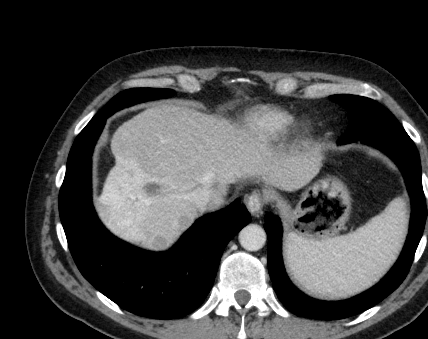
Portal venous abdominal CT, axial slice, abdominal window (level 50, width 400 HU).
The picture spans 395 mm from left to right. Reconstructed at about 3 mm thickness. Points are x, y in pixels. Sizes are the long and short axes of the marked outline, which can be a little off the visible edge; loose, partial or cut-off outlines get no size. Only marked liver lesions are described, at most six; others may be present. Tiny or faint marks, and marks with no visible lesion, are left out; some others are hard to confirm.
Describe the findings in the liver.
Three marked liver lesions are seen on this slice. (1) 16 x 13 mm hypoattenuating, poorly enhancing lesion in the right lobe, at (151, 189). (2) Rounded hypoattenuating lesion, 13 x 11 mm, in the right lobe, posteriorly, at (159, 241). (3) 12 x 11 mm rounded hypoattenuating focal lesion in the right liver lobe, posteriorly, subcapsular, at (183, 221).
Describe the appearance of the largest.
Lesion 1 is hypoattenuating to the liver parenchyma by about 85 HU (45 versus 130 HU).